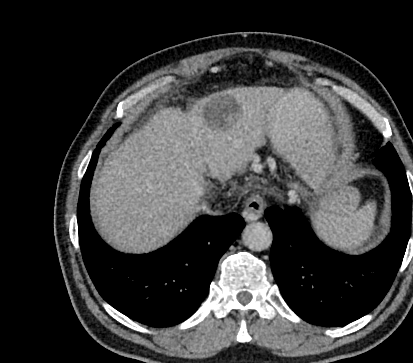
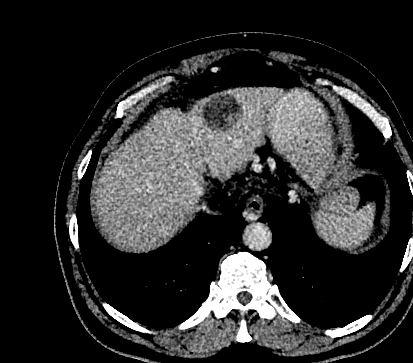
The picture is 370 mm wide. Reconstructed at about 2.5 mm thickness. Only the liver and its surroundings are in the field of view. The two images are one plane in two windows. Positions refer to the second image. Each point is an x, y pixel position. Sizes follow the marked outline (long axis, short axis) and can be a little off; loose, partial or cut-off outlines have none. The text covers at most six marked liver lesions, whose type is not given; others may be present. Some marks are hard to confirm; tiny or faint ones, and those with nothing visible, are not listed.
CT abdomen with intravenous contrast, portal venous phase, axial image, soft-tissue window, then liver window.
FINDINGS: There is a hypoattenuating lesion in the liver, measuring about 36 x 34 mm. Its attenuation is about 30 HU; the adjacent liver is about 85 HU.
Summary: Hypoattenuating lesion in the liver, up to 3.6 cm here.